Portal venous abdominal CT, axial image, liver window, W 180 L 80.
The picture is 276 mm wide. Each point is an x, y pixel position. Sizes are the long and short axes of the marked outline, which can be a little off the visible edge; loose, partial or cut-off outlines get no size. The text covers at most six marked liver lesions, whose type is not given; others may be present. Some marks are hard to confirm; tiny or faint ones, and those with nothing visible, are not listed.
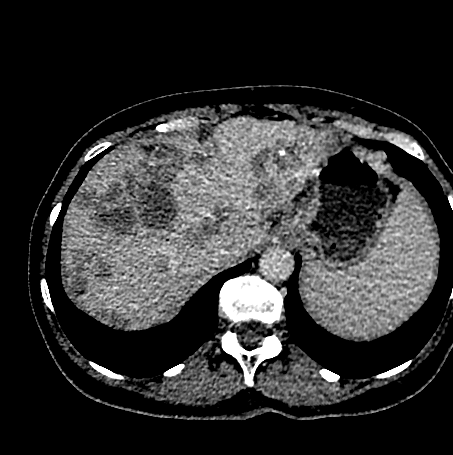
Description: There are at least four marked areas on this slice; they are parts of at least two liver lesions. (1a) Hypoattenuating part, 71 by 45 mm overall, mostly in the right hepatic lobe, at (142, 199). (1b) Hypoattenuating part, in the right liver lobe, subcapsular, at (84, 269). (2) Lobulated hypoattenuating lesion in the liver, at (263, 163). (1c) Hypoattenuating part, in the liver, at (197, 235). Part 1a's attenuation is about 55 HU; the adjacent liver is about 85 HU. It is partially enhancing, ranging from about 20 to 85 HU. It could be a cluster of lesions or two adjacent lesions that have merged.
IMPRESSION: Multiple liver lesions, up to 7.1 cm here. All are hypoattenuating to the liver.